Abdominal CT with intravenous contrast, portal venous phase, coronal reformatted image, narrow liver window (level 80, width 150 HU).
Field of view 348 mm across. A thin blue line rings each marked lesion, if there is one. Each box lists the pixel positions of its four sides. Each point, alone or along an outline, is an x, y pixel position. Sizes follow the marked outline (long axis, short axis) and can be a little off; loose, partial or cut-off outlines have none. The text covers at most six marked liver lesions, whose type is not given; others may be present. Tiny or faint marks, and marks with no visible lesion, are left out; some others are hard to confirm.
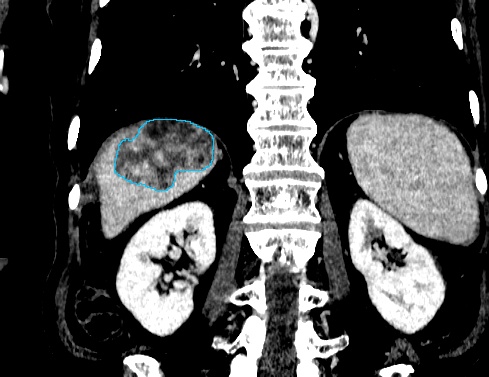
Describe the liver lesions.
Hypoattenuating mass in the right liver lobe, subcapsular, about 7.2 x 4.9 cm.
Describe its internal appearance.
It measures about 60 HU against about 110 HU in the liver around it. It enhances only in part, measuring from about 25 to 95 HU.